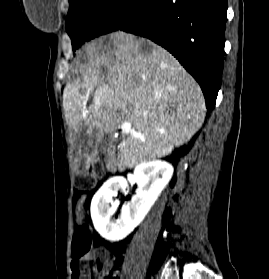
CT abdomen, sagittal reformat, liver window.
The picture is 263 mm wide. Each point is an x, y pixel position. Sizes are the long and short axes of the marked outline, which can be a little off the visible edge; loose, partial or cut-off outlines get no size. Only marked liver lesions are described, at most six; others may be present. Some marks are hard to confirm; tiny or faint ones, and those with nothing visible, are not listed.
Findings: This plane shows at least five marked areas, which belong to at least two liver lesions. (1a) Hypoattenuating part, in the liver, subcapsular, at (106, 46). (1b) Hypoattenuating part, in the liver, at (92, 141). (1c) Rounded hypoattenuating part, 17 by 14 mm, in the right hepatic lobe, subcapsular, at (145, 47). (2) Hypoattenuating lesion, in the right hepatic lobe, posteriorly, at (171, 108). (1d) Hypoattenuating part, 9 by 7 mm, in the right hepatic lobe, at (118, 112). Part 1a is hypoattenuating to the liver parenchyma by about 25 HU (80 versus 105 HU). It could be a cluster of lesions or two adjacent lesions that have merged.
IMPRESSION: Multiple liver lesions. All are hypoattenuating to the liver.